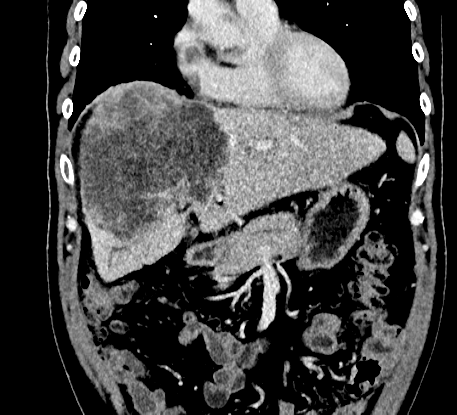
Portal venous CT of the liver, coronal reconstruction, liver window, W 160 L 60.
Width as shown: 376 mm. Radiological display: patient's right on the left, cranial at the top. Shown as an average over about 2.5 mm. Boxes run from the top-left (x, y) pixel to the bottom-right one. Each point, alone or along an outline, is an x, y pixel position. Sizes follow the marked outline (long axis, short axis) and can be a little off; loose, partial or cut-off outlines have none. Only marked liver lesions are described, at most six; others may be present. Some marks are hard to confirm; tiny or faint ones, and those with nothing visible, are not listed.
Description: There is a large hypoattenuating, poorly enhancing mass lesion mostly in the right hepatic lobe. It is hypoattenuating to the liver parenchyma by about 45 HU (40 versus 85 HU). Position: (138, 149).
Conclusion: Large hypoattenuating, poorly enhancing mass lesion mostly in the right hepatic lobe on this plane.